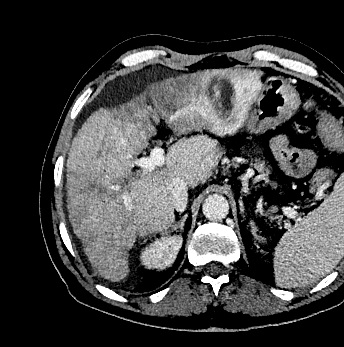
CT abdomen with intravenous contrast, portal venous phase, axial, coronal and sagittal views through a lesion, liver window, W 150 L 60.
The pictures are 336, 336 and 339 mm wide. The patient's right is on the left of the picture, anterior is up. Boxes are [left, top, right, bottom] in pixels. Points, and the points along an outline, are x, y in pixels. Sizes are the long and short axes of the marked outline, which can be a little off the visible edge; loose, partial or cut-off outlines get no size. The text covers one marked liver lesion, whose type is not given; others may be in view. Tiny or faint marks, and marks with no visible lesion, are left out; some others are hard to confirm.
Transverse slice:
There is an oval hypoattenuating mass in the left liver lobe, measuring about 40 by 27 mm. It is hypoattenuating to the liver parenchyma by about 55 HU (30 versus 85 HU). Position: [207, 77, 234, 116].
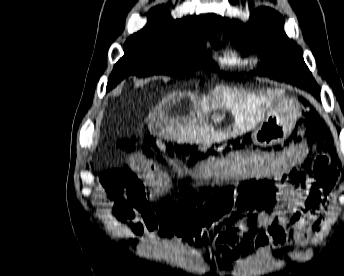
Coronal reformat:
29 by 23 mm. It lies within [206, 106, 233, 130].
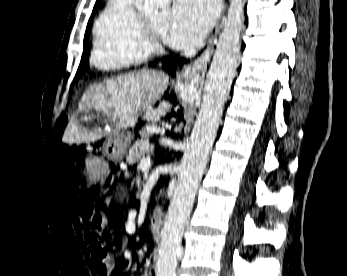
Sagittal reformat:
36 by 24 mm. Its bounding box is [77, 106, 113, 132].
IMPRESSION: The lesion is 2.8 x 3.9 x 2.6 cm in extent (transverse x anteroposterior x craniocaudal), about 12 mL.